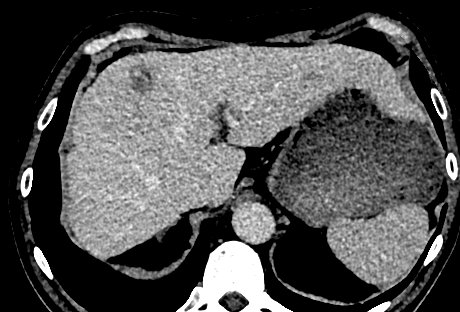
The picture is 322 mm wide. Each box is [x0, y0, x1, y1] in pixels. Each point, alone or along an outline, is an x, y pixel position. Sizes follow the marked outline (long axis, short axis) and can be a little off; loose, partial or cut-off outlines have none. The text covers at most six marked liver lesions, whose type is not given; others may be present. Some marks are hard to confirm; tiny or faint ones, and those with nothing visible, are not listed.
Liver CT, axial slice, liver window, W 160 L 80.
On this image: A hypoattenuating focal lesion is seen in the liver; it measures about 22 x 18 mm on this slice. It is hypoattenuating to the liver parenchyma by about 30 HU (70 versus 100 HU). Its bounding box is [130, 64, 155, 93].
Impression: Hypoattenuating focal lesion in the liver, up to 2.2 cm here.